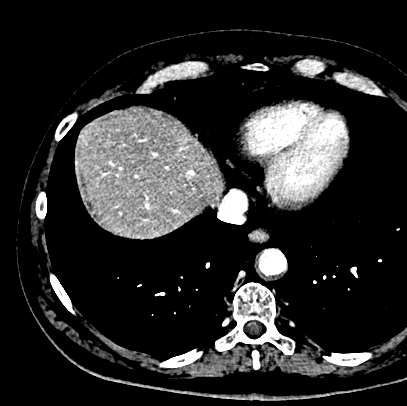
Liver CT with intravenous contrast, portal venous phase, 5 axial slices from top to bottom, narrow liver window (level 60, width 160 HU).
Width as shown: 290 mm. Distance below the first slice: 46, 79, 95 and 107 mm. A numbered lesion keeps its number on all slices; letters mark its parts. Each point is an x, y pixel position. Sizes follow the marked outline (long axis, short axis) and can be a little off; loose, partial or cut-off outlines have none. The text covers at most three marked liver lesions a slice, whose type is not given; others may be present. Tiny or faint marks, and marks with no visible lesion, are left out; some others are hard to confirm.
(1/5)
No focal liver lesion is marked on this slice. The liver measures about 80 HU.
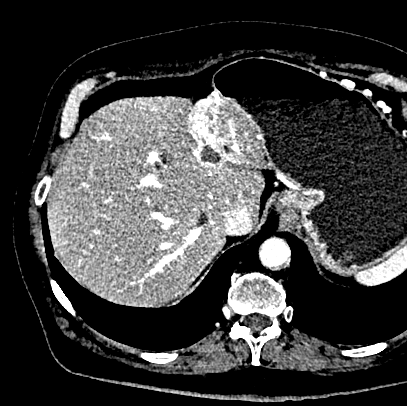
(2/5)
(1) Ovoid hypoattenuating focal lesion in the liver, about 13 x 8 mm. It measures about 40 HU against about 95 HU in the liver around it. Its margin is well defined. Location on the image: (208, 155).
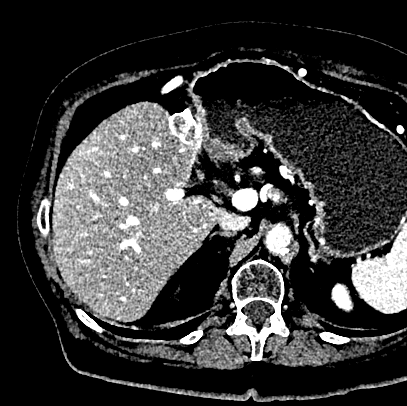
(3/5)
(2) This slice shows an oval heterogeneous focal lesion in the liver, subcapsular, about 25 x 18 mm. It contains markedly hyperattenuating material (over 500 HU).
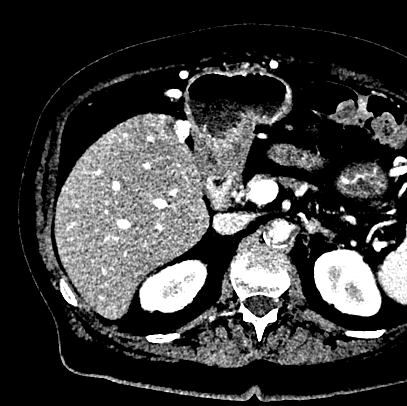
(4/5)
(2) Hypoattenuating, poorly enhancing lesion in the liver. It measures about 45 HU against about 80 HU in the liver around it. Position: (169, 127).
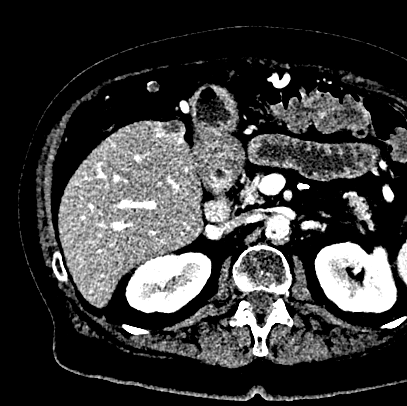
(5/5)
(2) An ovoid hypoattenuating focal lesion is seen in the liver, subcapsular. It is larger on the slices above. It measures about 35 HU against about 85 HU in the liver around it. It lies at (171, 127).
IMPRESSION: Two liver lesions are marked in the scan.